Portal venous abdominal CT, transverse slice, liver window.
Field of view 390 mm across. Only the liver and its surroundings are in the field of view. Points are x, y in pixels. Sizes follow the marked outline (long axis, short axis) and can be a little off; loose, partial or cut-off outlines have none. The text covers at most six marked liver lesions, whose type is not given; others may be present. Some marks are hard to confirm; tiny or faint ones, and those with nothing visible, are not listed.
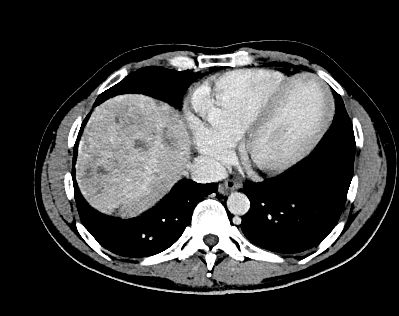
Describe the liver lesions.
This slice shows an almost isoattenuating mass lesion mainly in the right lobe, abutting the liver capsule, about 113 by 87 mm.